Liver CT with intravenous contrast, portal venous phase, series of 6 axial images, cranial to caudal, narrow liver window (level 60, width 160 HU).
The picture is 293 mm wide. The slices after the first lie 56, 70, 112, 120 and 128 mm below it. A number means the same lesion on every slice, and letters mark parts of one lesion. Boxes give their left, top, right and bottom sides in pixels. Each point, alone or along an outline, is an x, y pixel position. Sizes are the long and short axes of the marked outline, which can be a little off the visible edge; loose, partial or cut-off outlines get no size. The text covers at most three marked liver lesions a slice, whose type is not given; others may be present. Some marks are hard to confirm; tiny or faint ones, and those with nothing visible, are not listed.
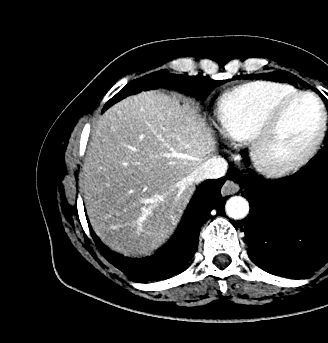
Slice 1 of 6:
(1) Hypoattenuating lesion in the left lobe, about 5 mm. It is too small to characterize. Position: left=179, top=101, right=183, bottom=105.
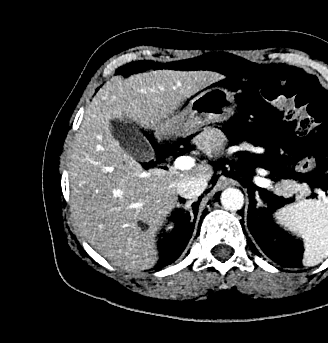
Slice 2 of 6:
(2) Hypoattenuating lesion in the right liver lobe, about 11 x 9 mm. It is hypoattenuating to the liver parenchyma by about 60 HU (15 versus 75 HU). Its margin is well defined. It lies within left=137, top=221, right=148, bottom=231.
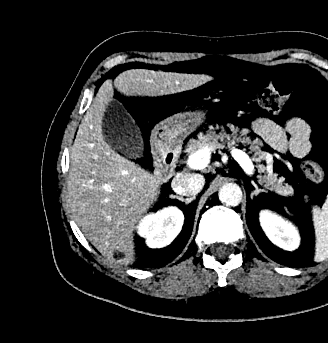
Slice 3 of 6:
(3) There is a rounded hypoattenuating focal lesion in the right lobe, measuring about 11 x 9 mm. Its attenuation is about 5 HU; the adjacent liver is about 65 HU. Its margin is well defined. Its bounding box is left=113, top=250, right=124, bottom=259.
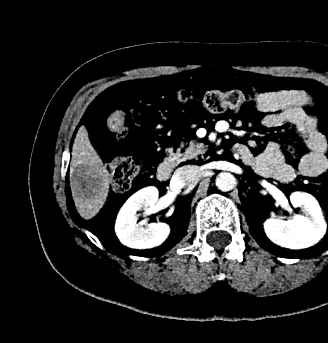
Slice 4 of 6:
(4) This slice shows a rounded hypoattenuating mass lesion in the right lobe, subcapsular, about 32 x 29 mm. It is hypoattenuating to the liver parenchyma by about 25 HU (50 versus 75 HU). Location on the image: left=71, top=164, right=102, bottom=198.
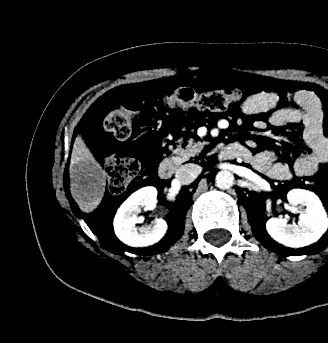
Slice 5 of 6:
(4) A lesion is seen in the right hepatic lobe; it measures about 39 x 30 mm on this slice. Location on the image: left=71, top=160, right=104, bottom=202.
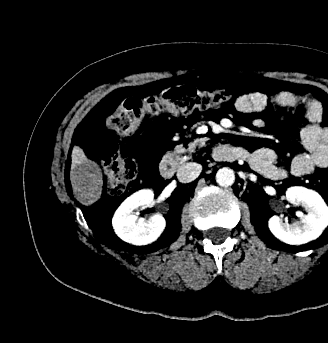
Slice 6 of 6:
(4) Lesion in the right liver lobe, subcapsular. Position: (85, 177).
IMPRESSION: The scan holds four marked liver lesions in both lobes.